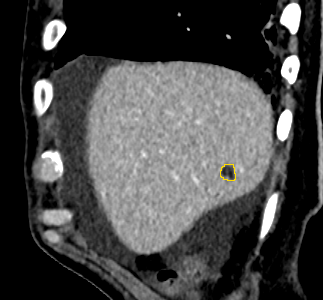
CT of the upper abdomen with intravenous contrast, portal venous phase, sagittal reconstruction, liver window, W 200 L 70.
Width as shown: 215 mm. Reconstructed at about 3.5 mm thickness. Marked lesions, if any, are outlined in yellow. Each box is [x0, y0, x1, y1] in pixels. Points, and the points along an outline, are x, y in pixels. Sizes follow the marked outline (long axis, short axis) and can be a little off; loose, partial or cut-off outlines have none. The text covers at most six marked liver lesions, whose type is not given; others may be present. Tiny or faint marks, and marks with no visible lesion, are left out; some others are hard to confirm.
- Findings: There is a hypoattenuating lesion in the right hepatic lobe, toward the back, measuring about 1.1 x 1.0 cm.
- Appearance: It is hypoattenuating to the liver parenchyma by about 75 HU (15 versus 90 HU). It is well circumscribed.
- Impression: Hypoattenuating lesion in the right hepatic lobe, up to 1.1 cm here.